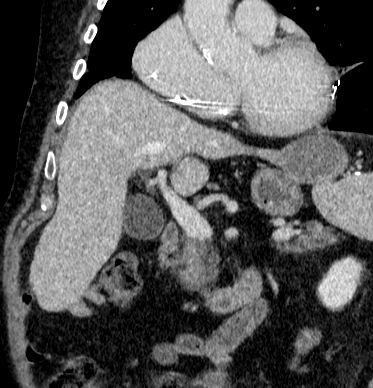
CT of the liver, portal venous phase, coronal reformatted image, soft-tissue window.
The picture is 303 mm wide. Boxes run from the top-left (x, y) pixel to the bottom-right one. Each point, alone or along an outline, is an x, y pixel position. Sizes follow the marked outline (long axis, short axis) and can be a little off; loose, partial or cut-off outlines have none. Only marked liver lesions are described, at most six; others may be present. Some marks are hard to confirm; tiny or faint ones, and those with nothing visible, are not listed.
Poorly enhancing, hypoattenuating mass lesion in the left hepatic lobe, subcapsular, about 5.4 x 3.8 cm. Its attenuation is about 50 HU; the adjacent liver is about 120 HU. Outline: 307,135 324,135 325,138 332,138 334,145 341,145 340,151 345,153 342,169 322,181 292,181 292,177 284,171 284,162 281,161 280,155 284,145 293,143 294,140 306,138.